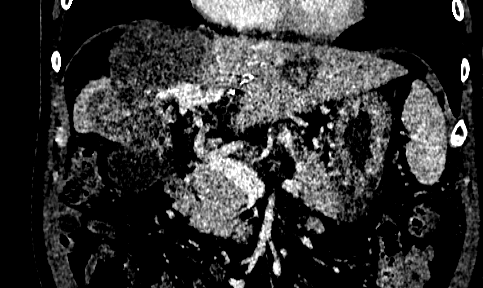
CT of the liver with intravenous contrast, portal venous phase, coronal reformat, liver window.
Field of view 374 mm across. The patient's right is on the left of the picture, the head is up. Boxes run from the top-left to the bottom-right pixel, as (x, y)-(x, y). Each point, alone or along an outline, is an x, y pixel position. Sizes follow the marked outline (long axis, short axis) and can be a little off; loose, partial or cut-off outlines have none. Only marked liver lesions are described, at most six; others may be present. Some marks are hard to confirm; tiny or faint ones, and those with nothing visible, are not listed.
On this image: This plane shows two marked liver lesions. (1) Lobulated hypoattenuating mass in the right lobe, subcapsular, 110 x 63 mm overall, within (87, 22)-(208, 146). (2) Rounded hypoattenuating mass, 33 x 31 mm, in the left liver lobe, within (278, 53)-(319, 91). Lesion 1 measures about 45 HU against about 95 HU in the liver around it. It is partially enhancing, ranging from about 15 to 80 HU. It may consist of adjoining lesions.
Summary: Two liver lesions in both lobes, the largest 11.0 cm on this plane.